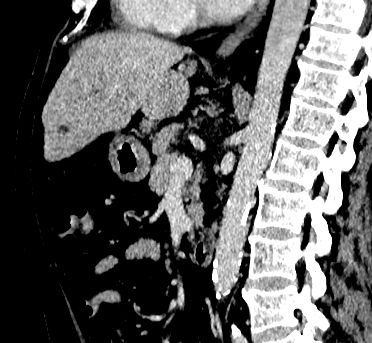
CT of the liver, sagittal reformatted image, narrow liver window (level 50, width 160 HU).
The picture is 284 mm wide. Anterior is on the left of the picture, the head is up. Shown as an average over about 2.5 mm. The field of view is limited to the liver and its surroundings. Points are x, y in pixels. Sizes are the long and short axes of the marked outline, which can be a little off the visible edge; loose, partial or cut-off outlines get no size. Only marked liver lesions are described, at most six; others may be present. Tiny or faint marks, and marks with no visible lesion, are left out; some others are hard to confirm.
FINDINGS: A hypoattenuating focal lesion is seen in the left liver lobe; it measures about 0.8 cm on this plane. It is too small to characterize. Location on the image: (62, 129).
Impression: Hypoattenuating focal lesion in the left liver lobe, 8 mm on this plane.